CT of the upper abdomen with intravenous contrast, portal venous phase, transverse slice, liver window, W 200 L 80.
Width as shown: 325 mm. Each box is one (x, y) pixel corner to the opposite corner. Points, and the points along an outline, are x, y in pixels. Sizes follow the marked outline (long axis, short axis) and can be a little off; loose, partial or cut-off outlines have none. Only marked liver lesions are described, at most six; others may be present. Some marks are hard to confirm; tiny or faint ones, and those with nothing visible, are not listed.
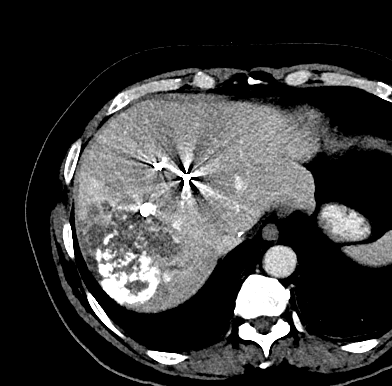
A large heterogeneous mass lesion is seen in the right hepatic lobe. It contains markedly hyperattenuating material (over 300 HU) at (112, 285). It lies at (119, 242).